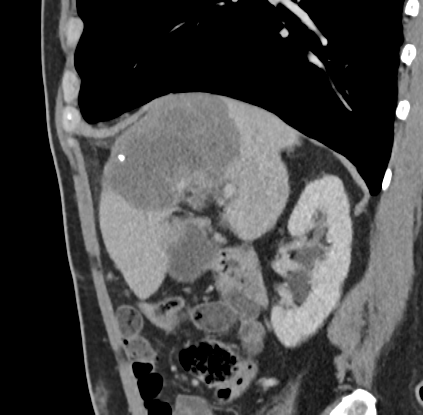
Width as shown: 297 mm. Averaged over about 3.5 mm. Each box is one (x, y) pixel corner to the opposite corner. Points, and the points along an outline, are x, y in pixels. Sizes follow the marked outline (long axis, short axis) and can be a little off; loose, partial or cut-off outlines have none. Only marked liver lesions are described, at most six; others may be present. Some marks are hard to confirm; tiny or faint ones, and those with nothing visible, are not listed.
CT abdomen with intravenous contrast, portal venous phase, sagittal reformat, soft-tissue window.
On this image: Hypoattenuating mass in the liver, subcapsular, about 99 x 72 mm. It measures about 40 HU against about 95 HU in the liver around it. It contains markedly hyperattenuating material (over 500 HU) at (121, 157). It lies within (109, 94) to (239, 210).
IMPRESSION: Hypoattenuating mass, 9.9 cm, in the liver.